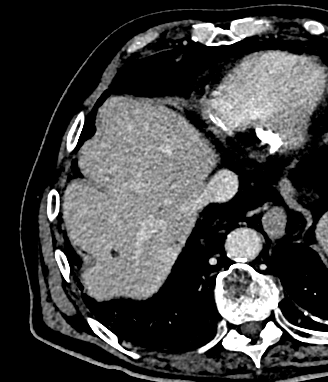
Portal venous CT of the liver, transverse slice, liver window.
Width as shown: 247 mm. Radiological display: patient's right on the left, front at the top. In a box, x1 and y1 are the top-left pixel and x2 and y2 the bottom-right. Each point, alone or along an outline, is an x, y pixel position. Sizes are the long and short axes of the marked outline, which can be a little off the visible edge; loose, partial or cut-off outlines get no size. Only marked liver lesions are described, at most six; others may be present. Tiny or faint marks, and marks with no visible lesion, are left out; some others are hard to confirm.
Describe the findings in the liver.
This slice shows a hypoattenuating lesion in the right liver lobe, about 0.6 cm. At this size it is too small to characterize.
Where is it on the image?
Location on the image: x1=111 y1=250 x2=118 y2=256.